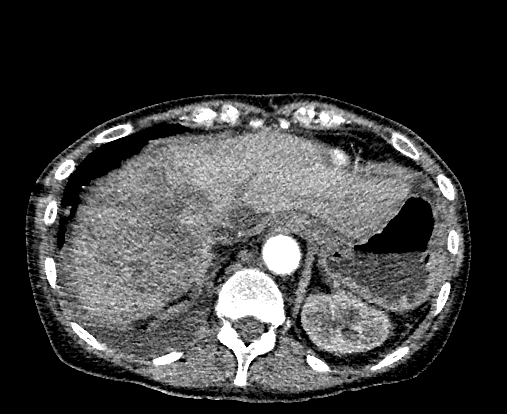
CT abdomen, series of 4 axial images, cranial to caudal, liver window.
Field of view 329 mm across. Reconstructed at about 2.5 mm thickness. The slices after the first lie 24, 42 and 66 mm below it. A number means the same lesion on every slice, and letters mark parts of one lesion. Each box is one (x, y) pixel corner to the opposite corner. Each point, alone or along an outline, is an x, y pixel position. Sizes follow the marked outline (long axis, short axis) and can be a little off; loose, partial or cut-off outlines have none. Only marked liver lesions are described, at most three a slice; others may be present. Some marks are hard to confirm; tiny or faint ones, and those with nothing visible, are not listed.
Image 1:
One marked liver lesion appears as two separate parts on this slice. (1a) Part, in the liver, at (180, 199). This slice passes near its upper end. (1b) Part in the liver, at (180, 252). This slice passes near its upper end.
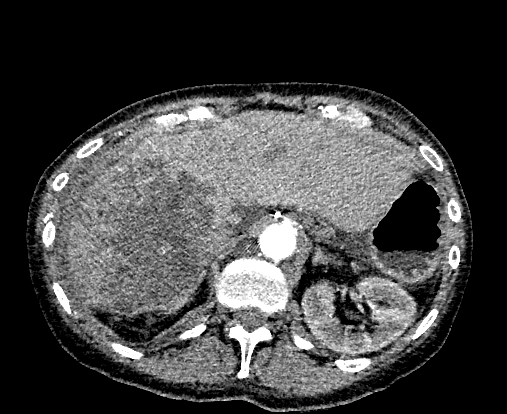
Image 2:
(1) A large lesion is seen mostly in the right hepatic lobe. It lies at (158, 215).
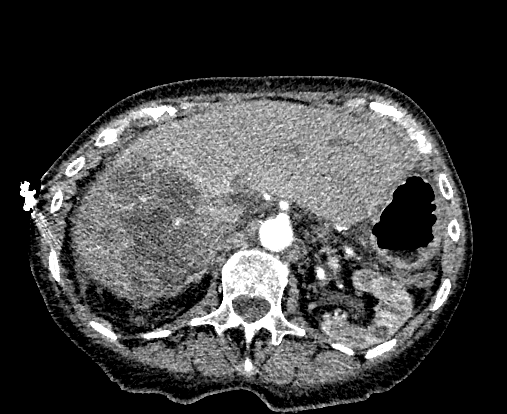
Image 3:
At least two marked liver lesions are seen on this slice. (1) Large lobulated mass, mainly in the right lobe, at (159, 220). (2) Lesion in the liver, at (239, 184). Lesion 1's outline is notched, as when neighboring lesions touch.
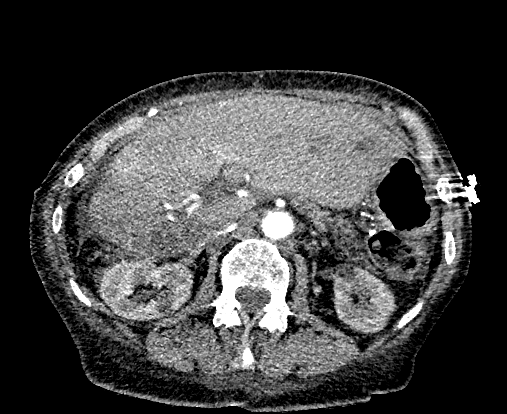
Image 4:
This slice shows two marked liver lesions. (1) Focal lesion in the right liver lobe, at (165, 241). It is larger on the slices above. (3) 1.3 x 0.8 cm lesion in the left hepatic lobe, within (356, 138) to (374, 152).
Impression: These slices show three marked liver lesions in both lobes.